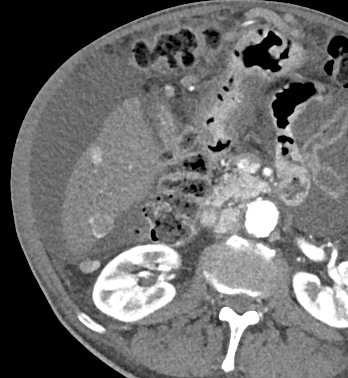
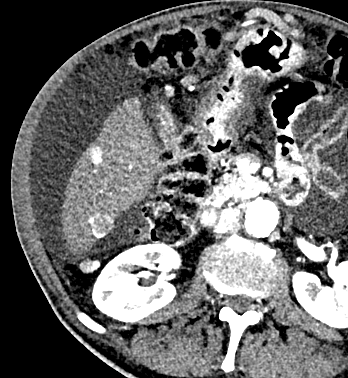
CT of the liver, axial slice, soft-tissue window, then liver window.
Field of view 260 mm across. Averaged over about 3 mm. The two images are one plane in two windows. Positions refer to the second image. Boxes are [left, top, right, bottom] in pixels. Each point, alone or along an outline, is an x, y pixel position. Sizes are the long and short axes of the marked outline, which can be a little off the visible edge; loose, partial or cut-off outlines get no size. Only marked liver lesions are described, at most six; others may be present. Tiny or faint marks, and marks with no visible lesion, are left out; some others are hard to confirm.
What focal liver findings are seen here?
Two marked liver lesions are seen on this slice. (1) Rounded hyperattenuating focal lesion, 19 x 17 mm, in the right lobe, outline 94,216 109,217 111,225 109,232 106,236 97,237 92,234 92,218. (2) 11 x 8 mm ovoid hyperattenuating lesion in the right hepatic lobe, outline 94,149 100,150 102,157 100,162 97,163 92,160 92,151.
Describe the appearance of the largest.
Lesion 1's attenuation is about 65 HU; the adjacent liver is about 45 HU.